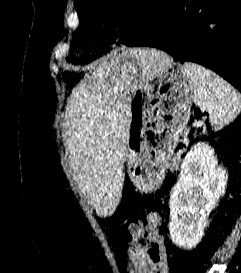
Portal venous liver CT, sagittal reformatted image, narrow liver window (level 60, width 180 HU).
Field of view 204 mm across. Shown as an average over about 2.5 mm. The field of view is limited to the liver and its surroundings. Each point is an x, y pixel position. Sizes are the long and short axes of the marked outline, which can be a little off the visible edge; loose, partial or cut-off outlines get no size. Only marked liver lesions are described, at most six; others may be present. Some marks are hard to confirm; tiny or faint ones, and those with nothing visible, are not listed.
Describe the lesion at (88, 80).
Hypoattenuating lesion in the liver.
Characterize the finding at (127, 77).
Heterogeneously enhancing mass in the liver.